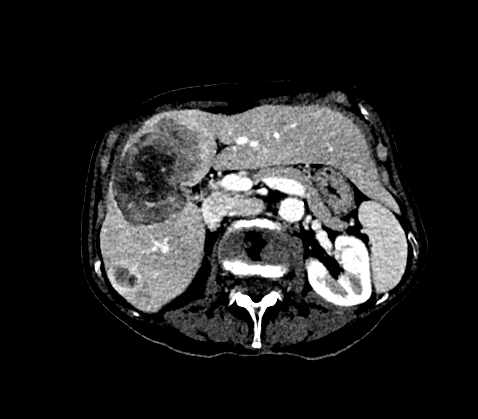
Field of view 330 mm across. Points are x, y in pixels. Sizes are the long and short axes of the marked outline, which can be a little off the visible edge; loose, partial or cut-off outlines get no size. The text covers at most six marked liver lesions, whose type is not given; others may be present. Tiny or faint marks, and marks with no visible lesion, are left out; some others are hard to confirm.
CT abdomen, axial image, liver window.
This slice shows two marked liver lesions. (1) 78 x 54 mm oval hypoattenuating lesion mostly in the right hepatic lobe, at (150, 184). (2) Hypoattenuating lesion in the right liver lobe, toward the back, at (122, 276). It is larger on the slices above. Lesion 1 is hypoattenuating to the liver parenchyma by about 65 HU (80 versus 145 HU). Its attenuation is heterogeneous, from about 30 to 120 HU. It is well circumscribed.